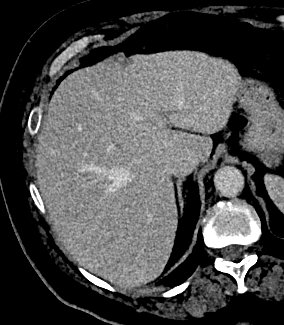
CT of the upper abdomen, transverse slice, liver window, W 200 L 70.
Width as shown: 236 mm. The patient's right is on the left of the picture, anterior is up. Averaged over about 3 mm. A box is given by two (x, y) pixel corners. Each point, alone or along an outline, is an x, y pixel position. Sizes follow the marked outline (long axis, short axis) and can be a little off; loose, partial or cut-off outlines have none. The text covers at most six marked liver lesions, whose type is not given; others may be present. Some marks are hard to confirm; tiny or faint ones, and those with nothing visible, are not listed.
FINDINGS: This slice shows a hypoattenuating focal lesion in the liver. It is larger on the slices below. Its attenuation is about 55 HU; the adjacent liver is about 80 HU. Location on the image: (115, 60).
IMPRESSION: Hypoattenuating focal lesion in the liver.